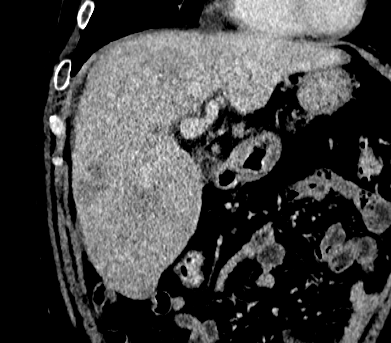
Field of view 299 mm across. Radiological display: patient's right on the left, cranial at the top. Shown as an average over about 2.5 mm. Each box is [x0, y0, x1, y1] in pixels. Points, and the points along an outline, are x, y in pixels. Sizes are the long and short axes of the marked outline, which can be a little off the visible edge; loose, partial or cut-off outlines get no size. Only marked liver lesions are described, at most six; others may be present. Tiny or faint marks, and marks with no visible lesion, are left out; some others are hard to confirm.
CT of the upper abdomen, coronal reformat, liver window.
On this image: Three marked liver lesions are seen on this plane. (1) Oval faintly hypoattenuating mass, 36 by 20 mm, in the right lobe, outline 91,161 103,161 110,166 110,169 105,182 105,189 100,197 95,201 82,203 76,197 76,190 79,183 86,177 87,166. (2) Slightly hypoattenuating focal lesion in the liver, at (145, 202). (3) Hypoattenuating lesion, in the liver, at (156, 131). Only its margin lies in this plane. Lesion 1 measures about 50 HU against about 65 HU in the liver around it.
Summary: Three liver lesions on this plane. All are hypoattenuating to the liver.